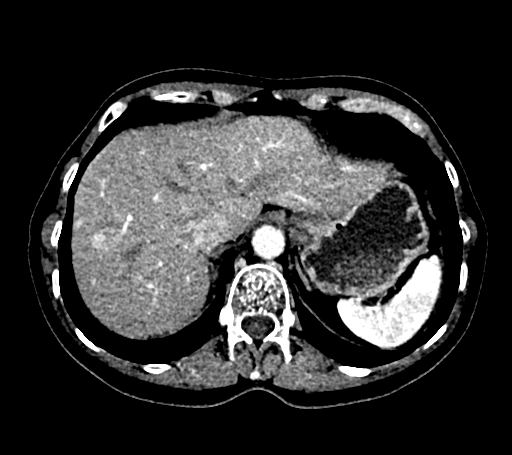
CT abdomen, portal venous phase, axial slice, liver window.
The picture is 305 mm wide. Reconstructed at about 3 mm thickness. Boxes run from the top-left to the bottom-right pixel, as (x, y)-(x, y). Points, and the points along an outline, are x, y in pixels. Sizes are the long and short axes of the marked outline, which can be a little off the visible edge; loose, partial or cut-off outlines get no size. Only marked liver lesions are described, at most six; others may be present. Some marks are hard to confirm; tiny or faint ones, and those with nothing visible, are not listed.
Findings: This slice shows a rounded hyperattenuating lesion in the right liver lobe, about 1.2 x 1.0 cm. It is hyperattenuating to the liver parenchyma by about 40 HU (130 versus 90 HU). It lies within (91, 233)-(109, 249).
IMPRESSION: Rounded hyperattenuating lesion in the right liver lobe, 1.2 cm on this slice.